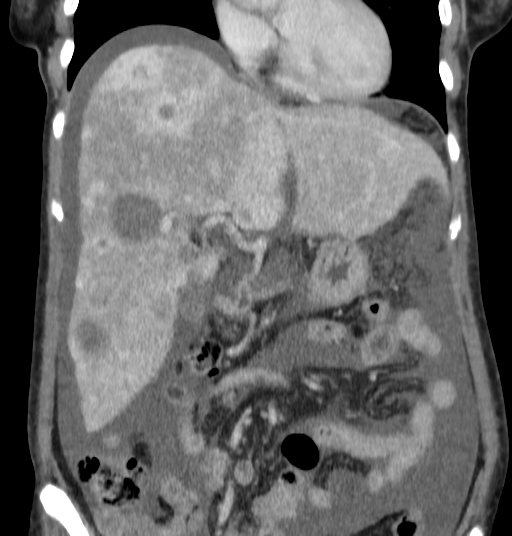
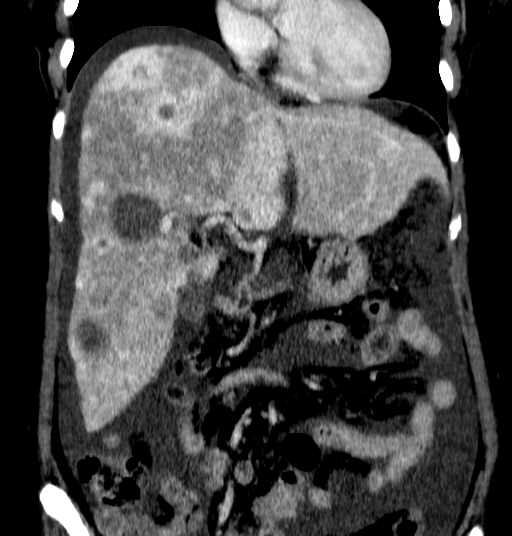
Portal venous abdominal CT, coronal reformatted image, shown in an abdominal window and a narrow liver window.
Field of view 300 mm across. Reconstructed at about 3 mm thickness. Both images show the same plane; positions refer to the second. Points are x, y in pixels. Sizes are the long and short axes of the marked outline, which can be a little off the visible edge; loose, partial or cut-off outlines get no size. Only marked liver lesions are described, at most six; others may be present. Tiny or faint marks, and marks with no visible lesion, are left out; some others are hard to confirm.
This plane shows ten marked liver lesions. (1) Hypoattenuating, poorly enhancing lesion, in the right hepatic lobe, at (132, 217). (2) 22 x 17 mm oval hypoattenuating, poorly enhancing focal lesion in the right hepatic lobe, at (92, 338). (3) Hypoattenuating focal lesion in the liver, at (184, 69). (4) Lesion in the liver, at (213, 129). (5) 13 x 12 mm round hypoattenuating, poorly enhancing focal lesion in the liver, at (187, 255). (6) Hypoattenuating lesion, in the liver, at (166, 112). Lesion 1's attenuation is about 35 HU; the adjacent liver is about 90 HU.